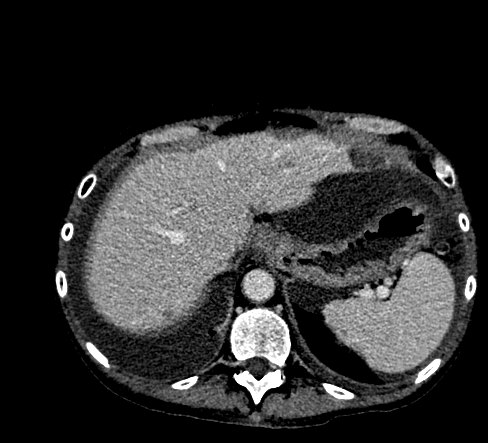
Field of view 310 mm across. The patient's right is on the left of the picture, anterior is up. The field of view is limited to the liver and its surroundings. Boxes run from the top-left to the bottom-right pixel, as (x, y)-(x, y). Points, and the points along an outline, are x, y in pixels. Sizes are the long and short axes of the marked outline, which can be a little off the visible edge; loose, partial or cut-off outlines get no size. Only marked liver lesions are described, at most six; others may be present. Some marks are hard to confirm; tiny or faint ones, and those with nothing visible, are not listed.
Liver CT with intravenous contrast, portal venous phase, axial slice, liver window, W 200 L 90.
Findings: Two marked liver lesions are seen on this slice. (1) Hypoattenuating lesion, in the left lobe, at (359, 151). (2) 21 by 6 mm poorly enhancing, hypoattenuating focal lesion in the left liver lobe, subcapsular, within (271, 128)-(304, 137).
IMPRESSION: Two liver lesions in the left lobe on this slice.